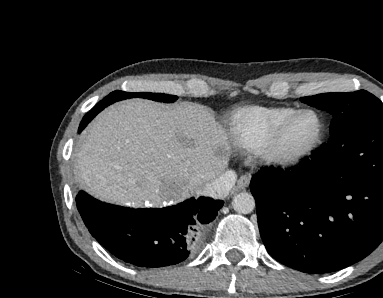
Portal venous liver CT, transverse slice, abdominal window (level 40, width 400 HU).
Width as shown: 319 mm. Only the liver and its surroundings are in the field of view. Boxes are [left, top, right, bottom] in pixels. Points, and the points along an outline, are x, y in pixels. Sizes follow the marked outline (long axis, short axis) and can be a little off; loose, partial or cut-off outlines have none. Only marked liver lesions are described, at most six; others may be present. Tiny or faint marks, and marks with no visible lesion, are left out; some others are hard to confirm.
Four marked liver lesions are seen on this slice. (1) 2.8 x 2.3 cm hypoattenuating lesion mostly in the right hepatic lobe, outline 163,177 180,177 185,179 187,181 187,186 184,194 180,198 175,200 170,201 160,200 157,194 158,192 157,186 159,180. (2) 2.0 x 1.0 cm oval hypoattenuating, poorly enhancing lesion in the liver, outline 178,131 182,131 191,137 195,143 194,147 190,148 181,145 175,138 175,134. (3) Rounded poorly enhancing, hypoattenuating lesion, 1.3 x 1.3 cm, in the liver, outline 220,144 223,144 228,148 229,152 225,158 219,158 214,154 214,149 216,146. (4) Rounded hypoattenuating lesion, in the right lobe, toward the back, at (142, 183). This slice passes near its upper end. Lesion 1 measures about 60 HU against about 90 HU in the liver around it.